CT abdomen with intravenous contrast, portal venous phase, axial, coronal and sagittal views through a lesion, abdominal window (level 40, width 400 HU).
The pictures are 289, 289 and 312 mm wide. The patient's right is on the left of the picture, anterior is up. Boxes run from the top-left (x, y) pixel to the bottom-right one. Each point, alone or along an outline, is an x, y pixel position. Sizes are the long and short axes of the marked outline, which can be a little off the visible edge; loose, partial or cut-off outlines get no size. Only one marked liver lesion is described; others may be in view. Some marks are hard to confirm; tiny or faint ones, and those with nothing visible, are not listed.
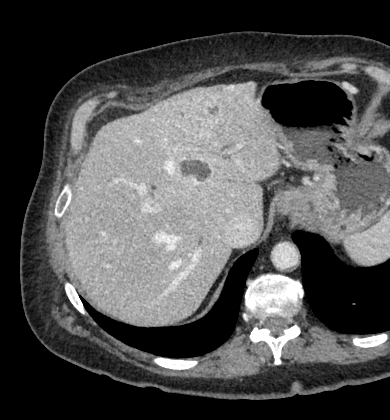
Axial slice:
This slice shows an ovoid hypoattenuating lesion in the liver, about 23 by 13 mm. It measures about 25 HU against about 125 HU in the liver around it. Its margin is well defined. Its outline runs through 187,160 196,160 206,164 209,169 209,174 201,180 191,174 184,175 181,171 180,163.
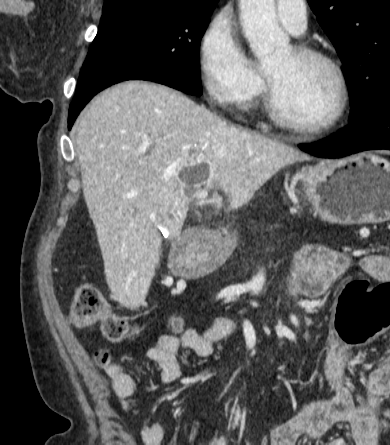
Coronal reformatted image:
23 by 17 mm. Its outline runs through 198,163 207,164 208,177 190,188 184,181 181,180 179,177 179,172 183,167 194,166.
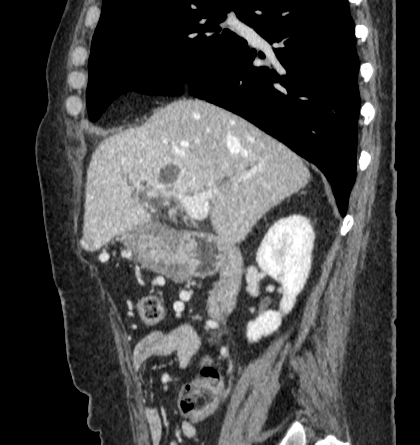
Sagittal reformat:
18 by 14 mm. Its edge follows 169,163 175,164 178,167 179,171 175,181 170,182 169,184 163,184 159,180 160,171 162,167.
IMPRESSION: The lesion spans 23 mm transverse, 17 mm anteroposterior and 20 mm craniocaudal, volume about 3.1 mL.